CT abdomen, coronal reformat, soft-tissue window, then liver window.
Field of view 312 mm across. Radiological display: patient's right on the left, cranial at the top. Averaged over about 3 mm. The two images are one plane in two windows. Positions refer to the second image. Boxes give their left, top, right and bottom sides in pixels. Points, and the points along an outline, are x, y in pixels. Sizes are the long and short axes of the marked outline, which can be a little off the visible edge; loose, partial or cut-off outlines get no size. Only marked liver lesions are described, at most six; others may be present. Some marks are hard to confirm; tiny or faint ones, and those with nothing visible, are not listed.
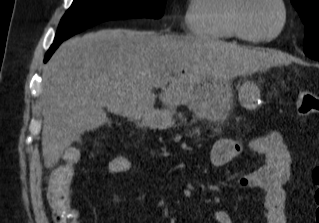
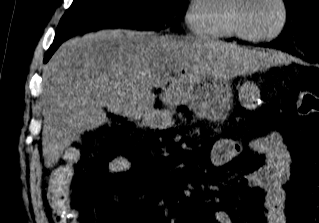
Description: There is a focal lesion in the left hepatic lobe, abutting the liver capsule. It lies at (211, 98).
Summary: Focal lesion in the left hepatic lobe on this plane.